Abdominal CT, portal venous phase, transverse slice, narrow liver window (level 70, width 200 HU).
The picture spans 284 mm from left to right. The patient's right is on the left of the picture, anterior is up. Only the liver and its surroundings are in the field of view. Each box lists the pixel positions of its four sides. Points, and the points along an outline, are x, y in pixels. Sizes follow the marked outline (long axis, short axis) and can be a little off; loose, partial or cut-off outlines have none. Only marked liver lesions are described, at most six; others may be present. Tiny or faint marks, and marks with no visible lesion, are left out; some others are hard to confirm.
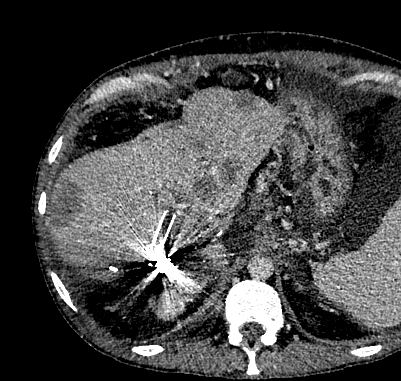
On this image: Four focal liver lesions are marked on this slice. (1) 34 x 21 mm oval hypoattenuating mass lesion in the right lobe, outline (64, 180) (75, 183) (80, 189) (81, 206) (79, 211) (70, 221) (63, 225) (55, 226) (49, 220) (49, 209) (58, 188). (2) Lobulated hypoattenuating, poorly enhancing mass, in the liver, at (206, 187). It is larger on the slices above. (3) Rounded mildly hypoattenuating lesion in the liver, at (198, 142). This slice passes near its upper end. (4) Hypoattenuating, poorly enhancing lesion, 15 x 12 mm, in the left liver lobe, outline (239, 93) (247, 93) (254, 98) (254, 106) (251, 109) (243, 110) (237, 106) (235, 97). Lesion 1 measures about 50 HU against about 80 HU in the liver around it.
IMPRESSION: Four liver lesions in both lobes on this slice. All are hypoattenuating to the liver.